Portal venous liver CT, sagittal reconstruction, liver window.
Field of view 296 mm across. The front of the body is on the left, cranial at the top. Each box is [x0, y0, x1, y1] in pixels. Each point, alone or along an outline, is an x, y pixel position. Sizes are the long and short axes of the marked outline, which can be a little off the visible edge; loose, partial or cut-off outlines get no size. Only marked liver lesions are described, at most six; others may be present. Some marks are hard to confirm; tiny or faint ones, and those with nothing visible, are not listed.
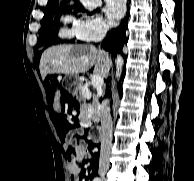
This plane shows two marked liver lesions. (1) 33 by 24 mm ovoid hypoattenuating mass lesion in the left liver lobe, outline 74,43 87,43 87,44 89,45 90,47 89,52 86,54 83,54 81,55 80,57 73,57 73,56 70,54 70,49 72,45 73,45. (2) Oval hypoattenuating lesion in the left hepatic lobe, at (50, 66). This plane passes near its edge. Lesion 1 measures about 70 HU against about 95 HU in the liver around it.